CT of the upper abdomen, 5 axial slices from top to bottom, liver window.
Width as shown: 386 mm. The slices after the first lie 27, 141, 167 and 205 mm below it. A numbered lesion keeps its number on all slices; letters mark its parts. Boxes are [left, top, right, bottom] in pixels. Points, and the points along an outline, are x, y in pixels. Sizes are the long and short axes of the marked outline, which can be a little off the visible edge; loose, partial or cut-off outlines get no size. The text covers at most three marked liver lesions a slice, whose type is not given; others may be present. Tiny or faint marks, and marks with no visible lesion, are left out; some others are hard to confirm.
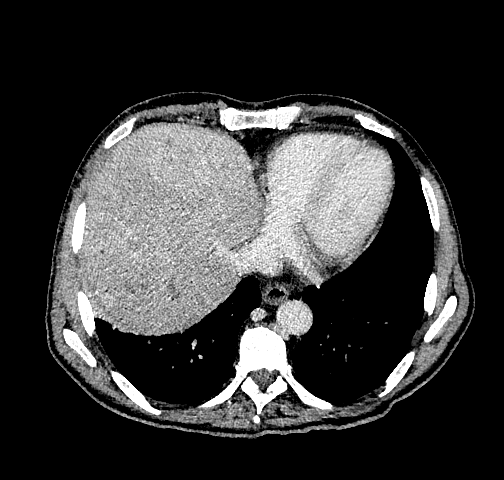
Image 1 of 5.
At least two marked liver lesions are seen on this slice. (1) 13 x 9 mm hypoattenuating lesion in the right lobe, within [168, 283, 181, 298]. (2) 4 mm hypoattenuating lesion in the liver, within [167, 140, 170, 144]. At this size, lesion 2 is too small to characterize. Lesion 1's attenuation is about 40 HU; the adjacent liver is about 65 HU.
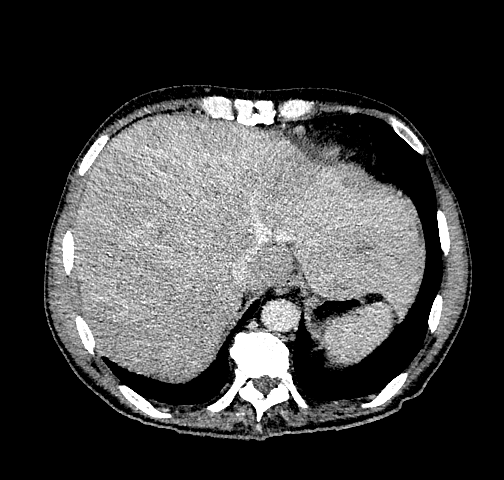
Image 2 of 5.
(3) Hypoattenuating lesion in the left hepatic lobe. It lies at (358, 249).
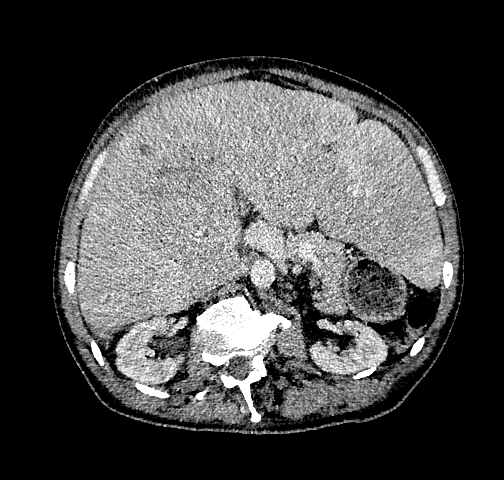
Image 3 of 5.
At least two marked liver lesions are seen on this slice. (4) Faintly hypoattenuating mass lesion, in the liver, at (188, 172). (5) Hypoattenuating lesion, 14 x 9 mm, in the liver, within [139, 144, 155, 155]. Lesion 4 is hypoattenuating to the liver parenchyma by about 10 HU (60 versus 70 HU).
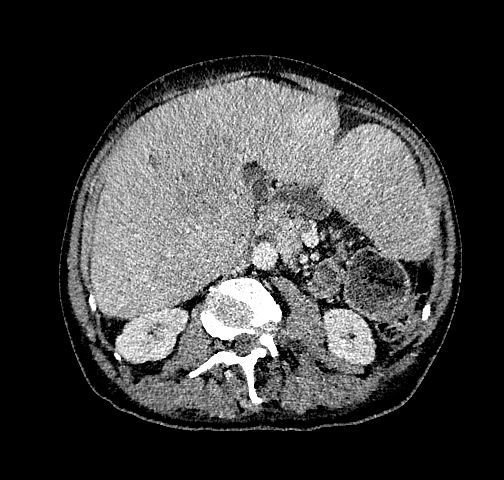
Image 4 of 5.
(4) This slice shows a hypoattenuating lesion in the liver. Position: (155, 165).
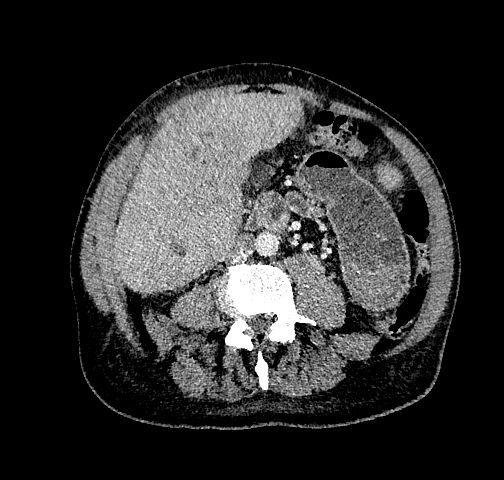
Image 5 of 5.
This slice shows two marked liver lesions. (6) Hypoattenuating lesion in the right liver lobe, at (177, 247). (7) Hypoattenuating lesion, 8 x 6 mm, in the liver, within [191, 148, 198, 158]. Lesion 6 measures about 40 HU against about 70 HU in the liver around it.
Conclusion: Seven marked liver lesions are seen on these slices in both lobes.